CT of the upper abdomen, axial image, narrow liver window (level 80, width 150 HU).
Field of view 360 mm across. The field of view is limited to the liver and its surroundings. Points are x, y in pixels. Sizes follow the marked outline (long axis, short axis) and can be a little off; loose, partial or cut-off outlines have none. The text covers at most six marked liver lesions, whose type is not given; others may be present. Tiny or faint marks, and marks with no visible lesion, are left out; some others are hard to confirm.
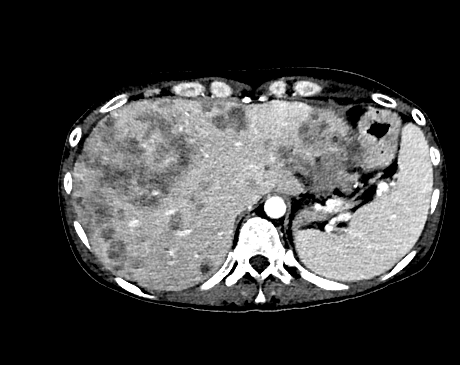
This slice shows at least six marked areas, which belong to at least five liver lesions. (1a) Hypoattenuating part, 128 by 80 mm overall, mainly in the right lobe, at (145, 167). (2) Large hypoattenuating mass lesion, mainly in the left lobe, at (322, 153). (3) 28 by 22 mm hypoattenuating focal lesion mainly in the left lobe, at (233, 120). (4) 13 by 10 mm hypoattenuating focal lesion in the right lobe, at (175, 223). (5) 10 by 10 mm rounded hypoattenuating lesion in the liver, at (206, 267). (1b) 6 mm hypoattenuating part in the liver, at (207, 107). Part 1a measures about 80 HU against about 105 HU in the liver around it. It may consist of adjoining lesions.